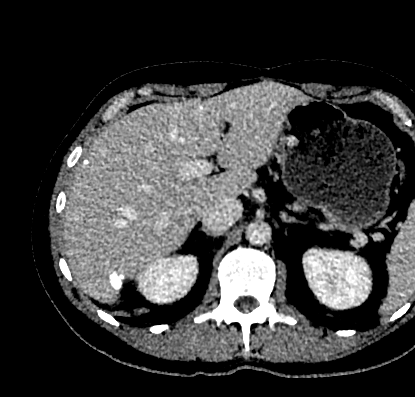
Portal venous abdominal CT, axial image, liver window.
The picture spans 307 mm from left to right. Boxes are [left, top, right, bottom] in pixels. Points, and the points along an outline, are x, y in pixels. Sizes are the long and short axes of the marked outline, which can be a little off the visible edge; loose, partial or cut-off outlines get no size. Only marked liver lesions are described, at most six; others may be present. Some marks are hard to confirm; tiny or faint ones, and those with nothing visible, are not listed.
Description: A markedly hyperattenuating focal lesion is seen in the right lobe, posteriorly, subcapsular; it measures about 12 x 9 mm on this slice. A markedly hyperattenuating focus of over 300 HU lies within it at (116, 282). It lies within [111, 274, 122, 289].
Impression: Markedly hyperattenuating focal lesion in the right lobe, 1.2 cm on this slice.